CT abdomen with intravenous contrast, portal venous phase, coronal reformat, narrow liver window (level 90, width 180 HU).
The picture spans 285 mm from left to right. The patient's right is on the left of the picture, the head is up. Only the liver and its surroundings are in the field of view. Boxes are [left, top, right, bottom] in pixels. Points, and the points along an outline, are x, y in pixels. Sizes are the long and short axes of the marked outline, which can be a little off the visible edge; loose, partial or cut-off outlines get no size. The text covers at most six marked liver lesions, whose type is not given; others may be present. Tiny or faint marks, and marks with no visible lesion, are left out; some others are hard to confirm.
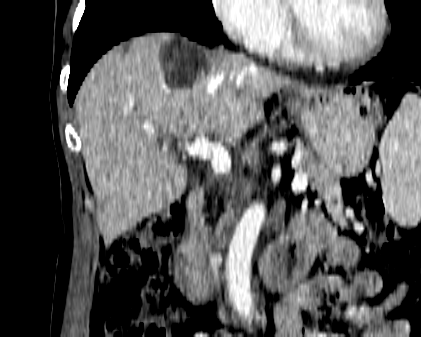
Description: This plane shows a poorly enhancing, hypoattenuating mass in the liver, subcapsular, about 3.9 x 3.2 cm. It measures about 45 HU against about 110 HU in the liver around it. It lies within [160, 36, 209, 88].
Impression: Poorly enhancing, hypoattenuating mass in the liver, up to 3.9 cm here.